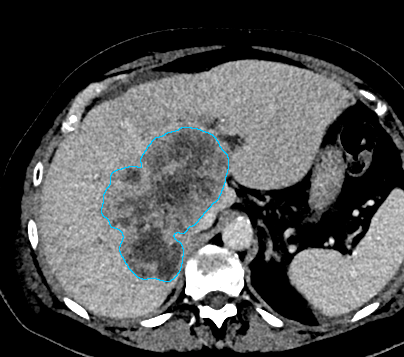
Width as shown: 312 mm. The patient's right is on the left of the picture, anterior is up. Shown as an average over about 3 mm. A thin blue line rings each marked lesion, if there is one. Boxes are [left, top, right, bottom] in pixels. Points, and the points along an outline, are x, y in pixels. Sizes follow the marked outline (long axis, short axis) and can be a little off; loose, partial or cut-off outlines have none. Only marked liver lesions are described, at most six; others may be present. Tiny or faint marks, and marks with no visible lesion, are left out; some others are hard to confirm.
Liver CT, axial slice, liver window, W 180 L 70.
Description: This slice shows a hypoattenuating mass lesion in the liver, about 12.3 x 7.6 cm. It is hypoattenuating to the liver parenchyma by about 40 HU (50 versus 90 HU). It is heterogeneous, ranging from about 25 to 80 HU.
Summary: Hypoattenuating mass lesion in the liver, up to 12.3 cm here.